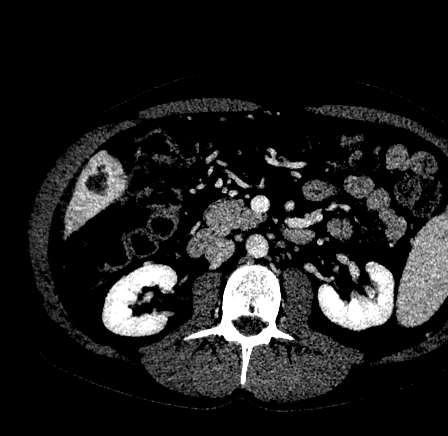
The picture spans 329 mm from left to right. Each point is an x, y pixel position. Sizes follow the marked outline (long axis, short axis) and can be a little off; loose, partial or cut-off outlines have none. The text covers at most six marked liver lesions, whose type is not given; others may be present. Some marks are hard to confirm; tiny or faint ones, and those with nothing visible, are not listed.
CT of the liver, portal venous phase, axial image, liver window.
On this image: A rounded hypoattenuating lesion is seen in the right liver lobe. This slice passes near its lower end. It is hypoattenuating to the liver parenchyma by about 80 HU (40 versus 120 HU). It is well circumscribed. Location on the image: (97, 183).
Summary: Rounded hypoattenuating lesion in the right liver lobe on this slice.